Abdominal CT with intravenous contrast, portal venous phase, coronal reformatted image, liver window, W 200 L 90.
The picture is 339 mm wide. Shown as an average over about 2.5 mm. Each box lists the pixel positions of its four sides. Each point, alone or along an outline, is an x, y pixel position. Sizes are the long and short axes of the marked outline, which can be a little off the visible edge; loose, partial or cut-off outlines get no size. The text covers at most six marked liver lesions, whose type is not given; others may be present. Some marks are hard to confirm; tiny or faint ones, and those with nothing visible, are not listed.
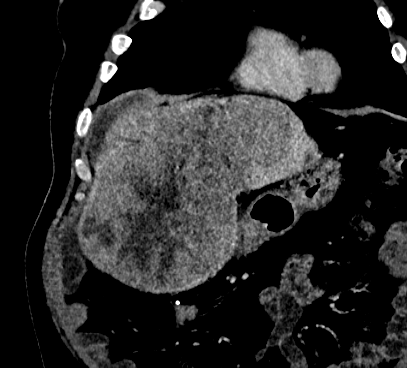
This plane shows two marked liver lesions. (1) Large hypoattenuating lesion, in the liver, subcapsular, at (162, 221). (2) 6 mm hypoattenuating focal lesion in the left lobe, within left=306, top=155, right=313, bottom=160. Lesion 1's attenuation is about 65 HU; the adjacent liver is about 90 HU. It enhances only in part, measuring from about 20 to 95 HU.